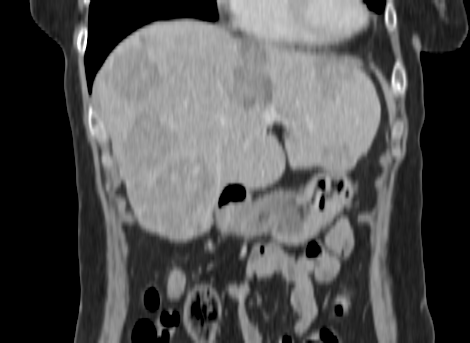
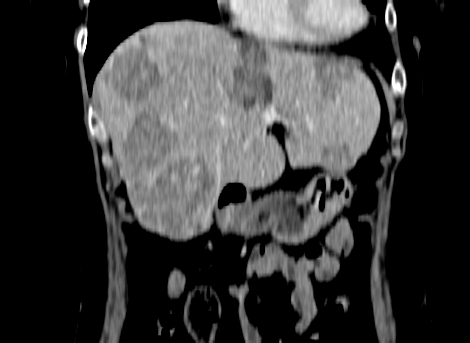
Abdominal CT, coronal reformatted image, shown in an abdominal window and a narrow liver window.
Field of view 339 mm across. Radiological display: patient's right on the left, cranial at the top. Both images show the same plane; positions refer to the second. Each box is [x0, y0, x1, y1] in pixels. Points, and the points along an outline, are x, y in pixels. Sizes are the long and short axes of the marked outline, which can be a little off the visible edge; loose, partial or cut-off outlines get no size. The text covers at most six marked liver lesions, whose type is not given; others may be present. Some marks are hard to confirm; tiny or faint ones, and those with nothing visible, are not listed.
Findings: Five focal liver lesions are marked on this plane. (1) Large lobulated hypoattenuating lesion in the liver, at (177, 206). (2) 4.9 x 4.0 cm hypoattenuating mass lesion in the liver, within [104, 38, 159, 103]. (3) 5.5 x 3.2 cm hypoattenuating lesion in the left liver lobe, within [228, 35, 272, 110]. (4) Hypoattenuating lesion, in the left liver lobe, at (333, 70). (5) Faintly hypoattenuating lesion, in the left lobe, at (332, 153). Lesion 1's attenuation is about 80 HU; the adjacent liver is about 100 HU. It could be a cluster of lesions or two adjacent lesions that have merged.
Conclusion: Multiple liver lesions. All are hypoattenuating to the liver.